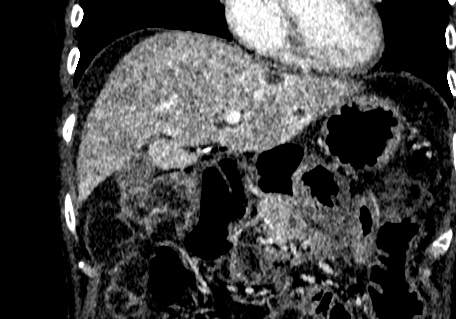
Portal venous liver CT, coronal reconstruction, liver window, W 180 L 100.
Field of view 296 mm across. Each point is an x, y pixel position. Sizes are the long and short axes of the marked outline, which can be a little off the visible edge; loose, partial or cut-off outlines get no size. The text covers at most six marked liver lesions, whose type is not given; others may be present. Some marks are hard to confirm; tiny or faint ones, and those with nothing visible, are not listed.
On this image: Two marked liver lesions are seen on this plane. (1) Rounded hypoattenuating lesion, 13 x 11 mm, in the left lobe, at (274, 77). (2) Hypoattenuating focal lesion, 8 mm, in the left lobe, at (299, 113). Lesion 1's attenuation is about 65 HU; the adjacent liver is about 125 HU. Its margin is well defined.
Conclusion: Multiple liver lesions in the left lobe, up to 1.3 cm here.